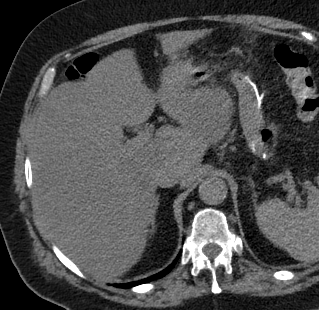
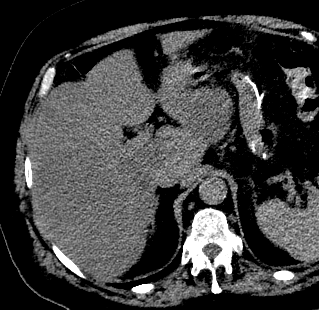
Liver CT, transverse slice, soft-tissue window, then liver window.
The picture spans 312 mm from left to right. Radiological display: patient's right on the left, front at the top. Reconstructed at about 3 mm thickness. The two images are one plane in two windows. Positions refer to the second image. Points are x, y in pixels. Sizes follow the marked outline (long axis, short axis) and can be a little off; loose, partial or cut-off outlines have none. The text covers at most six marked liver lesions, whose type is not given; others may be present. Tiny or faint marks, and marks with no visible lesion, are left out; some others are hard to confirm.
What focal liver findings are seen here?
Oval lesion in the left lobe, about 56 by 41 mm.
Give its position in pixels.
It lies at (211, 115).